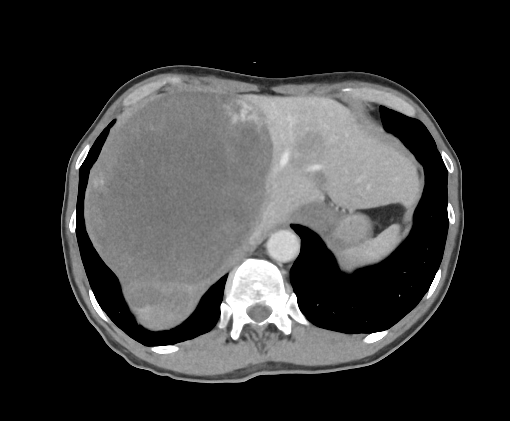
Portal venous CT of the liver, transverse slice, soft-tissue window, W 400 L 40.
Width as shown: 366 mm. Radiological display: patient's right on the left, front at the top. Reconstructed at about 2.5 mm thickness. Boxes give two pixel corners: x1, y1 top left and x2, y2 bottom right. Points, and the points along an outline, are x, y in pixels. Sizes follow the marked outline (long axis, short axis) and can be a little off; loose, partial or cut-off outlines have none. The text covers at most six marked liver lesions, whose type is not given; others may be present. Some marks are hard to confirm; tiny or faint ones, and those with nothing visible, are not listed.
Three marked liver lesions are seen on this slice. (1) 162 x 124 mm hypoattenuating, poorly enhancing lesion in the liver, subcapsular, within x1=89 y1=89 x2=272 y2=304. (2) Hypoattenuating lesion, 29 x 23 mm, in the left liver lobe, within x1=292 y1=131 x2=324 y2=166. (3) Poorly enhancing, hypoattenuating lesion, 12 x 10 mm, in the left liver lobe, within x1=312 y1=172 x2=327 y2=187. Lesion 1's attenuation is about 35 HU; the adjacent liver is about 100 HU.